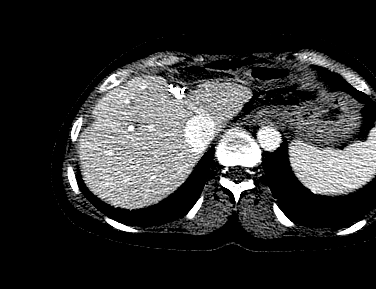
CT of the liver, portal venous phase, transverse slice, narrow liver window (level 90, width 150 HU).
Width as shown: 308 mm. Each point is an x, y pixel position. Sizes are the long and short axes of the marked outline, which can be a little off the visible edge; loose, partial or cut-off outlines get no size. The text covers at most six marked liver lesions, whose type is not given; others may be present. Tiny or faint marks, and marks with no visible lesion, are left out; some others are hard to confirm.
A hypoattenuating focal lesion is seen in the right hepatic lobe. It lies at (87, 118).